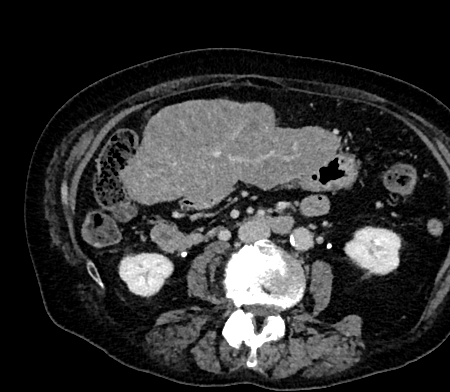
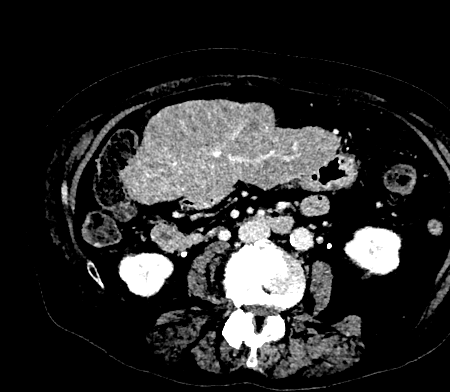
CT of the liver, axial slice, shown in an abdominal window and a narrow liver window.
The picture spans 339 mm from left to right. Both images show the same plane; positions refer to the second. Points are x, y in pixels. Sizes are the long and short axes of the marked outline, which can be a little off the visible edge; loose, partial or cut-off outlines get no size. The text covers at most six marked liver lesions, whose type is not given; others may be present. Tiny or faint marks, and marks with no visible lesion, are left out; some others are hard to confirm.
Findings: Faintly hypoattenuating focal lesion in the left hepatic lobe. It is hypoattenuating to the liver parenchyma by about 15 HU (55 versus 70 HU). It lies at (254, 127).
Summary: Faintly hypoattenuating focal lesion in the left hepatic lobe on this slice.